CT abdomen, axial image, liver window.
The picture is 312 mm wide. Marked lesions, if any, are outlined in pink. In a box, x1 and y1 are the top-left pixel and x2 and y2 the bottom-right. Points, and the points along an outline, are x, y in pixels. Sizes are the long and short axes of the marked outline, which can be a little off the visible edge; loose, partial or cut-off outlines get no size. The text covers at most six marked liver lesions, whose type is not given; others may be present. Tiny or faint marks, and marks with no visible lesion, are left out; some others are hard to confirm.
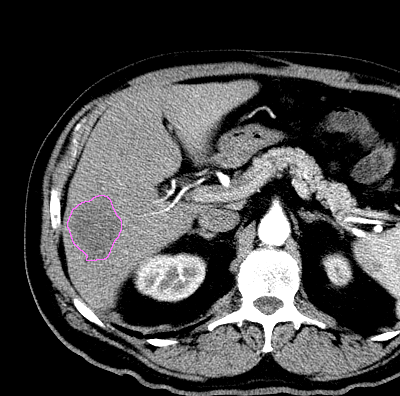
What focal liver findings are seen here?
Hypoattenuating mass lesion in the right liver lobe, about 51 by 40 mm.
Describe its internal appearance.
It is hypoattenuating to the liver parenchyma by about 20 HU (40 versus 60 HU).